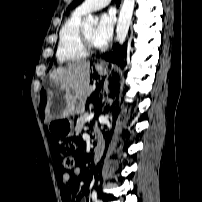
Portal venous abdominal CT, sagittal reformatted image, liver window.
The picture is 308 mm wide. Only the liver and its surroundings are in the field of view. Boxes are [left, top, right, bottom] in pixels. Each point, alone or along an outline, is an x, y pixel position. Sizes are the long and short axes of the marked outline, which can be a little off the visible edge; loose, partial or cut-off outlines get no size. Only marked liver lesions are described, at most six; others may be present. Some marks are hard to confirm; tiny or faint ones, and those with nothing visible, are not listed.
This plane shows four marked liver lesions. (1) 61 x 31 mm poorly enhancing, hypoattenuating lesion in the left hepatic lobe, outline 47,79 56,79 58,80 60,86 64,89 66,92 66,103 67,104 67,107 65,111 62,113 61,116 55,117 51,115 49,112 47,89 45,87 44,84 45,80. (2) Hypoattenuating lesion, in the left hepatic lobe, at (72, 92). (3) Hypoattenuating focal lesion, in the left lobe, at (64, 65). (4) 7 mm hypoattenuating lesion in the left lobe, outline 76,98 78,98 79,100 78,101 76,101. At this size, lesion 4 is too small to characterize. Lesion 1's attenuation is about 40 HU; the adjacent liver is about 90 HU.